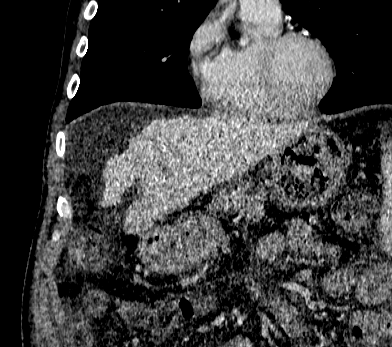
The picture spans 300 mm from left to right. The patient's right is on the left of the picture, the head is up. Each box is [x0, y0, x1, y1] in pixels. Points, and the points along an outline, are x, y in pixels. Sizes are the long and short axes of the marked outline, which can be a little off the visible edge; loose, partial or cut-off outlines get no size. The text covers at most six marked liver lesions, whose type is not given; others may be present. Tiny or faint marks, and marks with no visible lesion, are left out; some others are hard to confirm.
CT of the upper abdomen, coronal reconstruction, narrow liver window (level 60, width 180 HU).
No marked lesion here.